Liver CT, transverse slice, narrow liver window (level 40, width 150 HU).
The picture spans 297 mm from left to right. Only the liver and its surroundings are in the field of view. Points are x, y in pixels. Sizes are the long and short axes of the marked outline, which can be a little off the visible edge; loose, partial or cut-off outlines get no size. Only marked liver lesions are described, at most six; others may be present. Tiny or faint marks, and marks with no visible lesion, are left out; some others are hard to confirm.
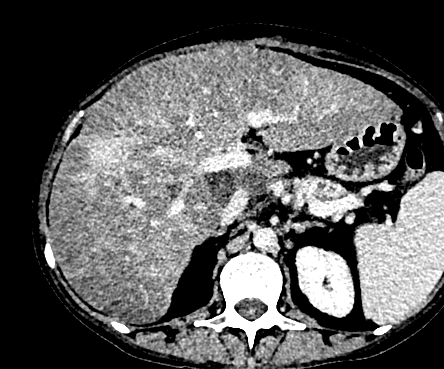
- Findings: This slice shows at least seven marked areas, which belong to at least three liver lesions. (1a) Part mostly in the right hepatic lobe, at (152, 179). (1b) Lobulated faintly hypoattenuating part in the right lobe, posteriorly, at (115, 304). (1c) Hypoattenuating part, in the liver, at (219, 186). (2) Faintly hypoattenuating focal lesion, in the right lobe, toward the front, at (109, 123). This slice passes near its lower end. (1d) Lobulated mildly hypoattenuating part in the right hepatic lobe, at (75, 156). (3) Faintly hypoattenuating focal lesion in the right lobe, posteriorly, at (66, 254).
- Impression: Multiple liver lesions.